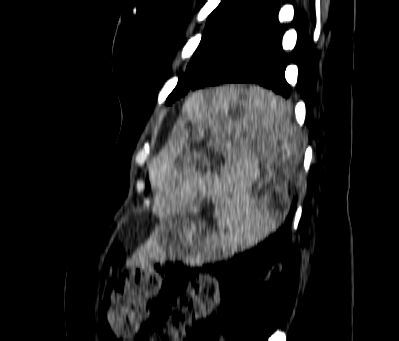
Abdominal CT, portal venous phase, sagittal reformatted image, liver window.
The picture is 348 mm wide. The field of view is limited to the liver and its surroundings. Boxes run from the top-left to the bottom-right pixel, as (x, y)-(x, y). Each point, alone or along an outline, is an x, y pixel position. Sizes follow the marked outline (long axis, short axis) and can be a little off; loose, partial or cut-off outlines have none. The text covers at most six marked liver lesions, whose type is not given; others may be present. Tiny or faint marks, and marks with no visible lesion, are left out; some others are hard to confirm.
FINDINGS: This plane shows at least three marked areas that join into one lesion outside it. (1a) Large hypoattenuating part in the right hepatic lobe, at (204, 148). (1b) Hypoattenuating part in the right hepatic lobe, 6.5 x 6.2 cm overall, within (158, 192)-(229, 257). (1c) Large hypoattenuating part in the right hepatic lobe, at (278, 166). Part 1a measures about 50 HU against about 75 HU in the liver around it. It may consist of adjoining lesions.